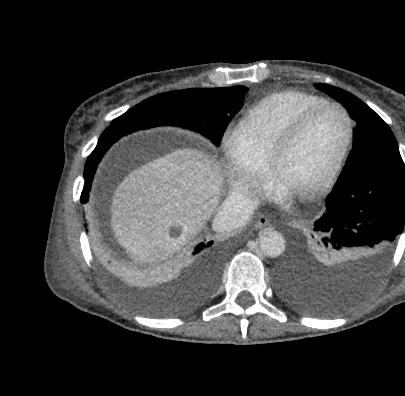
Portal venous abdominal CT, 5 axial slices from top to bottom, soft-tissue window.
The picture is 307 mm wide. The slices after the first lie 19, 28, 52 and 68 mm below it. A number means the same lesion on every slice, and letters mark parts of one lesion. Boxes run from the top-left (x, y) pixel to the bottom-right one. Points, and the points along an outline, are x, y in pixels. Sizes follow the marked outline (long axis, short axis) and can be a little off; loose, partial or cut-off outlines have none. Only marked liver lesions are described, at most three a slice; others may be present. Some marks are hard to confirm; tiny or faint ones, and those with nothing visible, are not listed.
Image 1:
(1) This slice shows a hypoattenuating lesion in the right lobe, about 10 by 10 mm. It is hypoattenuating to the liver parenchyma by about 80 HU (35 versus 115 HU). Its margin is well defined. It lies within (169, 225) to (181, 237).
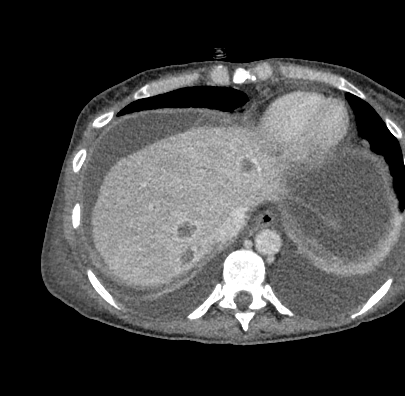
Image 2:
This slice shows three marked liver lesions. (2) 13 by 11 mm hypoattenuating, poorly enhancing lesion in the right lobe, within (178, 223) to (194, 236). (3) 11 by 11 mm rounded hypoattenuating, poorly enhancing focal lesion in the left liver lobe, within (241, 158) to (254, 171). (4) Hypoattenuating, poorly enhancing lesion, 11 by 8 mm, in the right liver lobe, posteriorly, within (181, 250) to (193, 262). Lesion 2 measures about 50 HU against about 115 HU in the liver around it. It is well circumscribed.
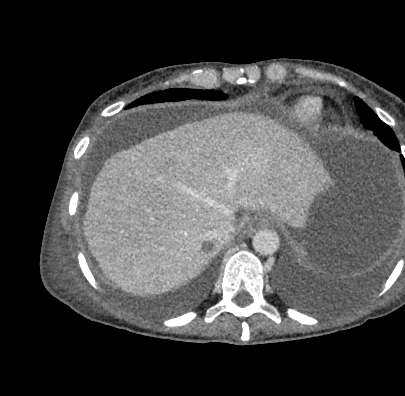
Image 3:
(5) This slice shows a round poorly enhancing, hypoattenuating lesion in the liver, about 10 by 9 mm. It is hypoattenuating to the liver parenchyma by about 75 HU (45 versus 120 HU). Its margin is well defined. Its bounding box is (202, 241) to (213, 251).
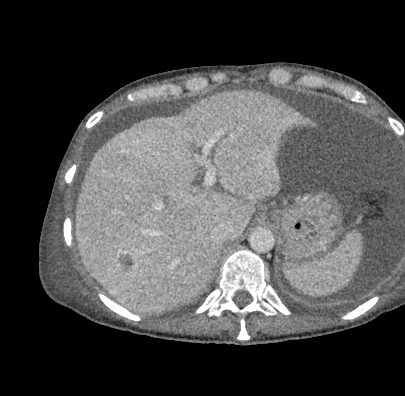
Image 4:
(6) There is a round poorly enhancing, hypoattenuating lesion in the right hepatic lobe, posteriorly, measuring about 11 by 10 mm. It measures about 60 HU against about 115 HU in the liver around it. It is well defined. Its bounding box is (119, 255) to (132, 269).
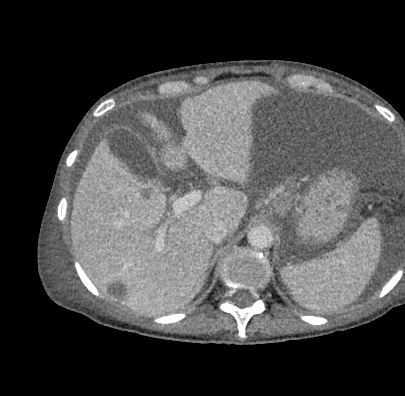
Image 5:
Two marked liver lesions are seen on this slice. (7) 16 by 14 mm poorly enhancing, hypoattenuating lesion in the right liver lobe, toward the back, within (107, 281) to (126, 299). (8) 11 by 9 mm poorly enhancing, hypoattenuating lesion in the right hepatic lobe, within (141, 187) to (153, 199). Lesion 7 is hypoattenuating to the liver parenchyma by about 75 HU (40 versus 115 HU).
Conclusion: Eight marked liver lesions are seen on these slices in both lobes. The largest spans 15 mm transverse, 14 mm anteroposterior and 15 mm craniocaudal, volume about 1.8 mL.